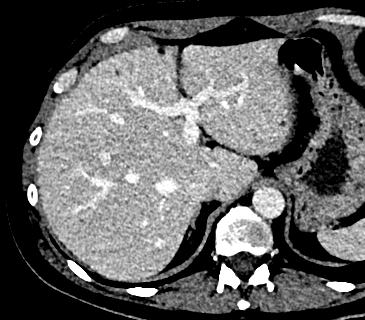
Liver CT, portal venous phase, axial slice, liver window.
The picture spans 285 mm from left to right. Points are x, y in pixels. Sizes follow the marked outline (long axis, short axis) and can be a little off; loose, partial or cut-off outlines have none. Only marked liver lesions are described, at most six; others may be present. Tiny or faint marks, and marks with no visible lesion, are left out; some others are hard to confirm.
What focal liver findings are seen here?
Three marked liver lesions are seen on this slice. (1) 7 mm hypoattenuating lesion in the liver, abutting the liver capsule, at (161, 50). (2) 4 mm hypoattenuating lesion in the left lobe, at (282, 123). (3) Hypoattenuating focal lesion, 3 mm, in the right hepatic lobe, anteriorly, at (117, 72). At this size, all are too small to characterize.